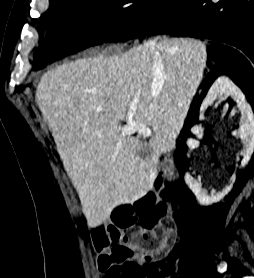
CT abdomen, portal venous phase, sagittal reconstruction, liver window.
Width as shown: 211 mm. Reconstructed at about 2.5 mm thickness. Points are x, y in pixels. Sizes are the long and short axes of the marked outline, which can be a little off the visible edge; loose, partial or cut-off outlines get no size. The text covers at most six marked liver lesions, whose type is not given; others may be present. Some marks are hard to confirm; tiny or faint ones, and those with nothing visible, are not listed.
On this image: This plane shows a hypoattenuating focal lesion in the right liver lobe, about 13 by 10 mm. Its attenuation is about 65 HU; the adjacent liver is about 100 HU. Location on the image: (145, 152).
Impression: Hypoattenuating focal lesion in the right liver lobe, 1.3 cm on this plane.